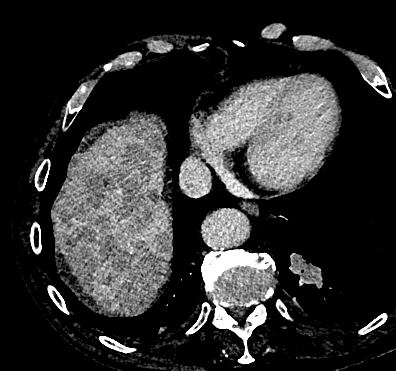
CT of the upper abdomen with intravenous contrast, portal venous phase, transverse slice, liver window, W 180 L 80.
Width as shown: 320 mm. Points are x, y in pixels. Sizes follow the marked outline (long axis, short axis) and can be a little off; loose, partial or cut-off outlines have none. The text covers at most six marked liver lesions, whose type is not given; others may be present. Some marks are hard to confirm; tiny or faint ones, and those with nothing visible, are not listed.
FINDINGS: There are at least eight marked areas on this slice; they are parts of at least two liver lesions. (1a) Large slightly hypoattenuating part, in the right liver lobe, at (142, 265). This slice passes near its upper end. (1b) Lobulated mildly hypoattenuating part, in the right lobe, at (134, 199). This slice passes near its upper end. (1c) Hypoattenuating part in the right lobe, at (97, 185). It is larger on the slices below. (1d) Hypoattenuating part, in the right liver lobe, at (71, 243). This slice passes near its upper end. (1e) Hypoattenuating part in the right liver lobe, at (67, 218). This slice passes near its upper end. (1f) Hypoattenuating part in the right lobe, at (163, 240). This slice passes near its upper end. Part 1a's attenuation is about 75 HU; the adjacent liver is about 90 HU. It could be a cluster of lesions or two adjacent lesions that have merged.
IMPRESSION: Multiple liver lesions in the right lobe. All are hypoattenuating to the liver.